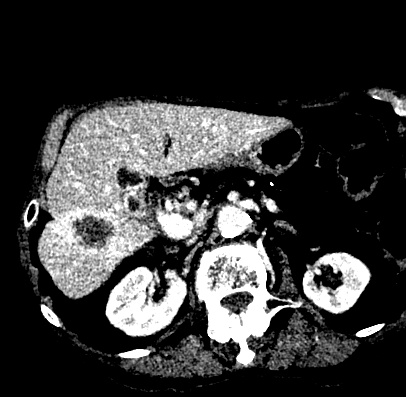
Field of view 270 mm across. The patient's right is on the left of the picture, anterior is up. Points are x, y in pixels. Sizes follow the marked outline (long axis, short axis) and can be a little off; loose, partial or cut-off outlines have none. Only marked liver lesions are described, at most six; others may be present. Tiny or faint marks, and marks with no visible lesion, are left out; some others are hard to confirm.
Portal venous abdominal CT, axial image, liver window.
There is a poorly enhancing, hypoattenuating lesion in the right hepatic lobe, measuring about 27 x 21 mm. It is hypoattenuating to the liver parenchyma by about 90 HU (55 versus 145 HU). Its margin is well defined.